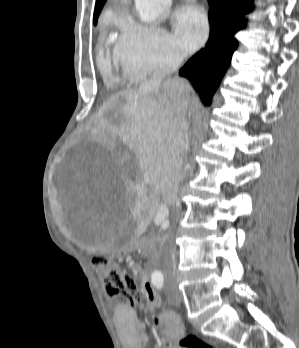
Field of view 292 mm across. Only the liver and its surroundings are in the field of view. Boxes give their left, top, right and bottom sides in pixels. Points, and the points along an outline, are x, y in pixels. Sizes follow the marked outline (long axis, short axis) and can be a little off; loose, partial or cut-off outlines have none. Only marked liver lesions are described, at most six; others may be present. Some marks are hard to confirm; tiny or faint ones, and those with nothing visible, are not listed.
Liver CT, portal venous phase, sagittal reconstruction, soft-tissue window.
At least two marked liver lesions are seen on this plane. (1) Large poorly enhancing, hypoattenuating mass, in the left lobe, at (93, 182). (2) 32 x 24 mm hypoattenuating lesion in the left lobe, outline (117, 96) (124, 96) (126, 100) (126, 103) (124, 106) (126, 120) (123, 124) (119, 124) (118, 126) (113, 126) (112, 124) (109, 124) (103, 118) (103, 111) (105, 106) (107, 104) (109, 104) (111, 100) (113, 100). Lesion 1's attenuation is about 40 HU; the adjacent liver is about 95 HU.